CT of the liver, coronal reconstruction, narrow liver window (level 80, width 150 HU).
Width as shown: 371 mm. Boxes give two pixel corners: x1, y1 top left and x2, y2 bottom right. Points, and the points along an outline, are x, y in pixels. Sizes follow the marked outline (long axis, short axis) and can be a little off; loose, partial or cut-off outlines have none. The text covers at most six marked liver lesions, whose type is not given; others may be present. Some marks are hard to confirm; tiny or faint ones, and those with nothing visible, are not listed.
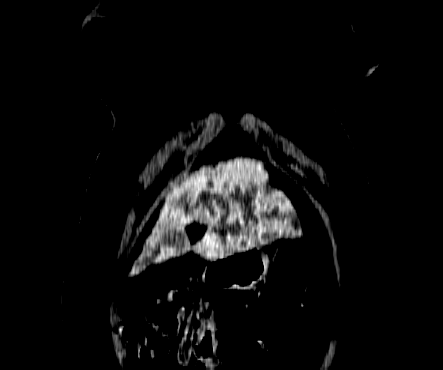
{"findings": "One marked liver lesion appears as two separate parts on this plane. (1a) Large hypoattenuating part in the left liver lobe, subcapsular, at (242, 216). (1b) Hypoattenuating part, 4.2 x 2.2 cm overall, in the liver, outline 167,227 176,227 177,230 181,230 186,239 186,244 183,250 173,250 172,247 166,247 165,244 162,244 162,250 158,259 150,259 149,262 142,262 140,257 142,254 148,253 148,245 162,244 162,236.", "appearance": "Part 1a measures about 75 HU against about 110 HU in the liver around it. Its attenuation is heterogeneous, from about 30 to 115 HU. It may consist of adjoining lesions."}